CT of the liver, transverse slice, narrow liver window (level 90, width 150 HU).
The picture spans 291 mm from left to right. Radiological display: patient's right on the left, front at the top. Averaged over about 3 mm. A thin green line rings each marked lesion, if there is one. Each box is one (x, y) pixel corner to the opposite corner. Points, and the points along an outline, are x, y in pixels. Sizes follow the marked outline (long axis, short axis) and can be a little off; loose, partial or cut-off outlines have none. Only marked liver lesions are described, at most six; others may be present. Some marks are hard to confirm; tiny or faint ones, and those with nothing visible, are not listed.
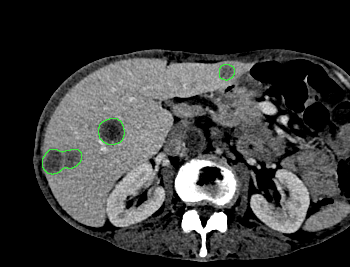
Three marked liver lesions are seen on this slice. (1) 3.3 x 1.9 cm hypoattenuating lesion in the right lobe, at (54, 161). (2) Round hypoattenuating lesion, 2.1 x 2.1 cm, in the right lobe, at (111, 131). (3) 1.3 x 1.2 cm round hypoattenuating lesion in the left liver lobe, at (226, 71). Lesion 1 measures about 60 HU against about 95 HU in the liver around it.